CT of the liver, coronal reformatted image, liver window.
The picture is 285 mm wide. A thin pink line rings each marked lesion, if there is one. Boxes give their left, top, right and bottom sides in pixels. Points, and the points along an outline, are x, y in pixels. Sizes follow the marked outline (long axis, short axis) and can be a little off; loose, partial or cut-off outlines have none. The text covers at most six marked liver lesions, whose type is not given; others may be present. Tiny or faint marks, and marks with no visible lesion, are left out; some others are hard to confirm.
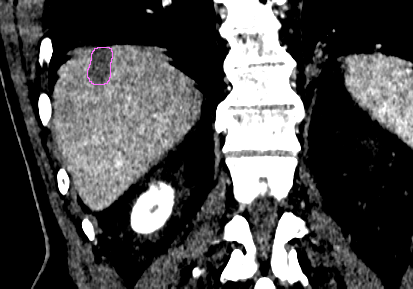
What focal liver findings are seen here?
There is an oval hypoattenuating focal lesion in the right hepatic lobe, subcapsular, measuring about 26 by 15 mm.
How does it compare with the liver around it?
It measures about 45 HU against about 100 HU in the liver around it.